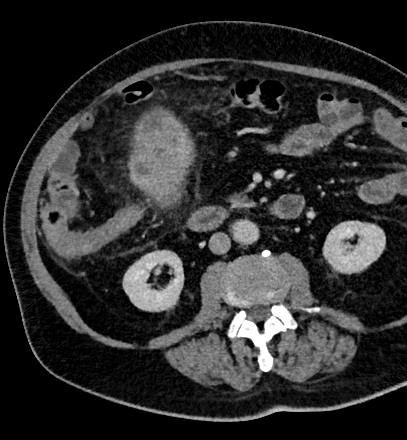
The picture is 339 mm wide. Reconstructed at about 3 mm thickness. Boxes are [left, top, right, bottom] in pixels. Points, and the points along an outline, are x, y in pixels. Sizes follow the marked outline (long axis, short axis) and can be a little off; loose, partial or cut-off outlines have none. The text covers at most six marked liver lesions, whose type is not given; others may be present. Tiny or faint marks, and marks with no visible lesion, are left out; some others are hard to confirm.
Portal venous liver CT, axial slice, abdominal window (level 60, width 360 HU).
FINDINGS: Large lesion in the liver. This slice passes near its lower end. It enhances only in part, measuring from about 25 to 90 HU. It lies at (161, 155).
IMPRESSION: Large lesion in the liver on this slice.